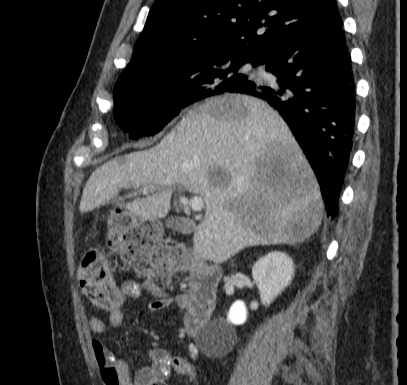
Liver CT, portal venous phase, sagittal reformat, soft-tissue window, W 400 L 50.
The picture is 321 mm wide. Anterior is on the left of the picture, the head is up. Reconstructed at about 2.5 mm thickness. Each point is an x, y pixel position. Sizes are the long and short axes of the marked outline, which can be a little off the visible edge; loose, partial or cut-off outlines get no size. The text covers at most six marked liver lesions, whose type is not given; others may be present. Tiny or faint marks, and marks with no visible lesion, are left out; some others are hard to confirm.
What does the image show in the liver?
Four focal liver lesions are marked on this plane. (1) Hypoattenuating, poorly enhancing lesion, 8.1 x 7.0 cm, in the right liver lobe, abutting the liver capsule, at (280, 178). (2) 4.6 x 2.3 cm hypoattenuating, poorly enhancing mass mostly in the right hepatic lobe, at (228, 108). (3) 2.2 x 1.8 cm hypoattenuating, poorly enhancing lesion in the liver, at (219, 178). (4) Hypoattenuating lesion, 0.7 x 0.5 cm, in the liver, subcapsular, at (123, 160). At this size, lesion 4 is too small to characterize.
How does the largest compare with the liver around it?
Lesion 1 is hypoattenuating to the liver parenchyma by about 40 HU (60 versus 100 HU).